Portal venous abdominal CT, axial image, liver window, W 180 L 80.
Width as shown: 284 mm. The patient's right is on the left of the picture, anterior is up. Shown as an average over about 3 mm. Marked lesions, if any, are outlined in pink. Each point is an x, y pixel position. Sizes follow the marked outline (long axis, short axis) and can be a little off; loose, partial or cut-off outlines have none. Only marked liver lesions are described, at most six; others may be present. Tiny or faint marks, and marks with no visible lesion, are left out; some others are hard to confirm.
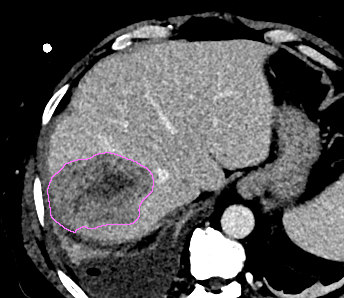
Findings: This slice shows a hypoattenuating lesion in the right lobe, about 89 x 62 mm. It measures about 65 HU against about 100 HU in the liver around it. It is partially enhancing, ranging from about 30 to 85 HU.
Conclusion: Hypoattenuating lesion in the right lobe, up to 8.9 cm here.